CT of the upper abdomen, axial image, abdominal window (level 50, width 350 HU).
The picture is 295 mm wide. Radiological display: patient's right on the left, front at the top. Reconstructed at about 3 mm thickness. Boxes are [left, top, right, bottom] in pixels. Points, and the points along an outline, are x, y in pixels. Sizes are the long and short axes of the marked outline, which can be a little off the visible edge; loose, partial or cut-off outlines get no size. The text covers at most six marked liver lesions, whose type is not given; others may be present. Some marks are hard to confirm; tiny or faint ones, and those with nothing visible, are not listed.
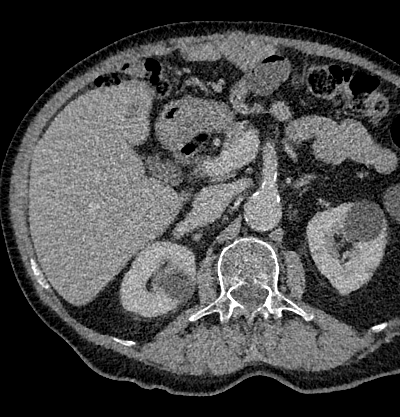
- Findings: There is an oval hypoattenuating lesion in the liver, measuring about 1.4 x 0.9 cm.
- Appearance: It is hypoattenuating to the liver parenchyma by about 35 HU (35 versus 70 HU).
- Position: [126, 103, 140, 118].
- Impression: Oval hypoattenuating lesion in the liver, up to 1.4 cm here.